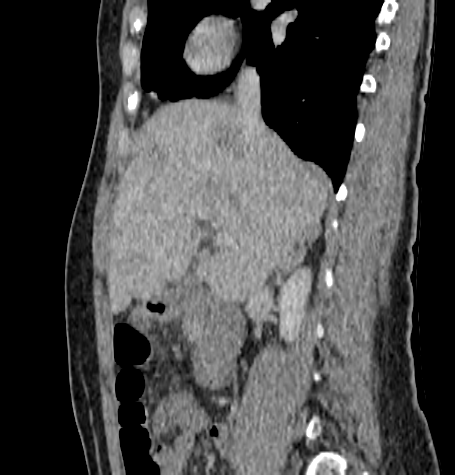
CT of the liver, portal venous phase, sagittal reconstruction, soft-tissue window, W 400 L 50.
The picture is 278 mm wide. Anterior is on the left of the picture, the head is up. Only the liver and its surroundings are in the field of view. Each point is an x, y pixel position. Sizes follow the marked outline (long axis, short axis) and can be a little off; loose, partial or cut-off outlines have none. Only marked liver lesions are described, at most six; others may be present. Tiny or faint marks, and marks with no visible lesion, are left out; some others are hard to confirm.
Findings: This plane shows a hypoattenuating lesion in the liver. Only its margin lies in this plane. It is hypoattenuating to the liver parenchyma by about 30 HU (65 versus 95 HU). Location on the image: (229, 138).
Summary: Hypoattenuating lesion in the liver.